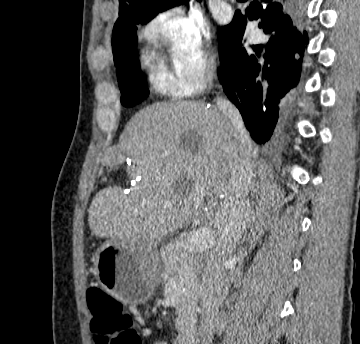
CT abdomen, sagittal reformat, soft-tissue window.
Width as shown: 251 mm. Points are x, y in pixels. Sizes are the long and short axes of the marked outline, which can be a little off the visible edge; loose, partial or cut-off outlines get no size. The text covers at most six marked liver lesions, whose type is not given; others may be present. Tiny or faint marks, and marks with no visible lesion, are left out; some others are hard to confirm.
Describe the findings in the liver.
At least two marked liver lesions are seen on this plane. (1) Hypoattenuating lesion, 19 x 18 mm, in the liver, at (191, 142). (2) Hypoattenuating focal lesion, 16 x 14 mm, in the liver, at (183, 186).
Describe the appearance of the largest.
Lesion 1 is hypoattenuating to the liver parenchyma by about 50 HU (35 versus 85 HU).